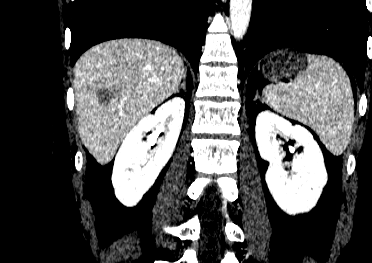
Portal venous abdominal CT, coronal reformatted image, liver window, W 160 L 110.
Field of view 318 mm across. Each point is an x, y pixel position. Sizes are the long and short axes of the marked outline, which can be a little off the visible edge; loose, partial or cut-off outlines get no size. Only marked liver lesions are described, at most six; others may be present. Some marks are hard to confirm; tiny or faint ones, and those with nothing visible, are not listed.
A hypoattenuating lesion is seen in the right lobe. It measures about 90 HU against about 135 HU in the liver around it. Location on the image: (105, 95).